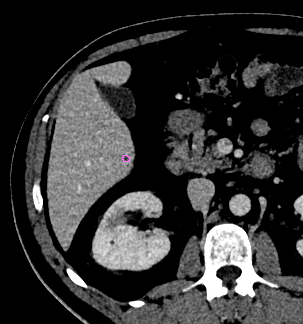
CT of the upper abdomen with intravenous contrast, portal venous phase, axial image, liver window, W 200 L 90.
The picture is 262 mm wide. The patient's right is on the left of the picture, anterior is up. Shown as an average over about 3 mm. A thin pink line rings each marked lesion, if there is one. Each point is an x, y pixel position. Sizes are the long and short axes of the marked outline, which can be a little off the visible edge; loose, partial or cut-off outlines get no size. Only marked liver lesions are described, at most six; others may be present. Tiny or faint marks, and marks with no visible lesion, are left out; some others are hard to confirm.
FINDINGS: This slice shows a hypoattenuating lesion in the right hepatic lobe, about 0.5 cm. It is too small to characterize.
Summary: Hypoattenuating lesion, 5 mm, in the right hepatic lobe.